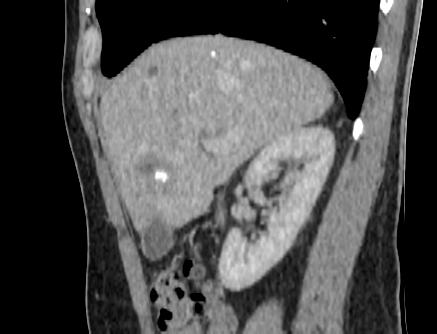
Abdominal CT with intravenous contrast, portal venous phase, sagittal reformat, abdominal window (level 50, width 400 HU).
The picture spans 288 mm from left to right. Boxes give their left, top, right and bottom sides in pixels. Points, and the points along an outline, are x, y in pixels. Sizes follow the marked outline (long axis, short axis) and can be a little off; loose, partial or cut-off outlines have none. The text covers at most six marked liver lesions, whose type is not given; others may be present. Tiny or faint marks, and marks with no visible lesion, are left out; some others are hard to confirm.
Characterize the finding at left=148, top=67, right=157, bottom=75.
Hypoattenuating lesion in the liver, about 7 mm. It is too small to characterize.
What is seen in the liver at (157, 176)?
Heterogeneous lesion in the liver. It is heterogeneous, ranging from about 40 to 235 HU.